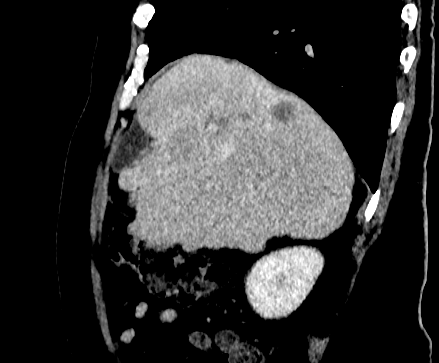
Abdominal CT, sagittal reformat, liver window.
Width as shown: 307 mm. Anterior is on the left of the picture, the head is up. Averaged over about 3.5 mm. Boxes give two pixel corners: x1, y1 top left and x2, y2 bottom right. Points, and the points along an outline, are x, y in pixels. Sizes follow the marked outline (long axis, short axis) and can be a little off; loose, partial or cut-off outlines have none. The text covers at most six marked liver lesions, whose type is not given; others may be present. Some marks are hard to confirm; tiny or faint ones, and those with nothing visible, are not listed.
- Findings: Two marked liver lesions are seen on this plane. (1) Faintly hypoattenuating focal lesion in the right lobe, at (180, 145). (2) Rounded hypoattenuating focal lesion, 16 by 14 mm, in the right hepatic lobe, toward the back, within x1=273 y1=102 x2=293 y2=122.
- Appearance: Lesion 1 measures about 75 HU against about 85 HU in the liver around it.
- Impression: Two liver lesions in the right lobe on this plane.